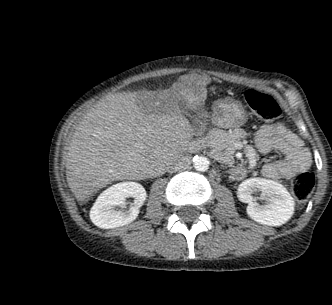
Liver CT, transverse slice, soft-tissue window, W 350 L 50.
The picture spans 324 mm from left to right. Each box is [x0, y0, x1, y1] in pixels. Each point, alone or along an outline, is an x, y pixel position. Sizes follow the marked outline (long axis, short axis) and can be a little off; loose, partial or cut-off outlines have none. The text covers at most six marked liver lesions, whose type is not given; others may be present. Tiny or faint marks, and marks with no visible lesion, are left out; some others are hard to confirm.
Two marked liver lesions are seen on this slice. (1) Oval hypoattenuating lesion, 40 by 25 mm, in the liver, abutting the liver capsule, outline 155,90 164,91 167,94 173,102 172,109 169,112 163,114 144,114 140,112 134,104 135,94 140,91 154,91. (2) Hypoattenuating lesion in the left lobe, at (192, 87). Lesion 1's attenuation is about 50 HU; the adjacent liver is about 80 HU.